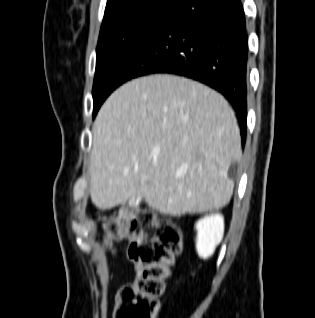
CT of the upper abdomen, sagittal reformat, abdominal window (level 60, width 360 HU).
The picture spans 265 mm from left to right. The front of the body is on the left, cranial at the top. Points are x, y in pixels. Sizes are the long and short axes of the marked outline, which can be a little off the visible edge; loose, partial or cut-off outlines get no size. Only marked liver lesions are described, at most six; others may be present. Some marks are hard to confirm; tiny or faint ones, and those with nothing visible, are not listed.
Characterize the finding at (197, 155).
Hypoattenuating lesion in the right hepatic lobe, toward the back. Only its margin lies in this plane. It measures about 90 HU against about 120 HU in the liver around it.
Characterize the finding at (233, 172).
Hypoattenuating focal lesion in the right hepatic lobe, posteriorly, about 16 x 10 mm. It is hypoattenuating to the liver parenchyma by about 110 HU (10 versus 120 HU).